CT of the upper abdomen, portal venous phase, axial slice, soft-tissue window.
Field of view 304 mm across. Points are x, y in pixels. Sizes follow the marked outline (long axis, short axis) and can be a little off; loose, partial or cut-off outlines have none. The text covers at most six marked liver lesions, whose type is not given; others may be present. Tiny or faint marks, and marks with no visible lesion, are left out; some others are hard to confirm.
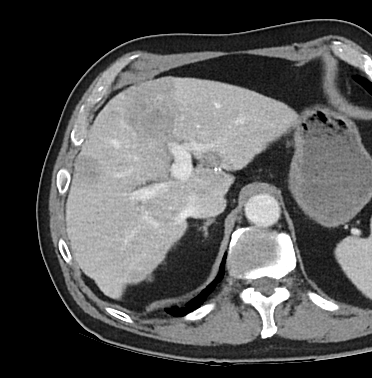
- Findings: This slice shows at least four marked liver lesions. (1) 51 by 45 mm round hypoattenuating lesion in the liver, at (150, 108). (2) Rounded hypoattenuating lesion, 26 by 23 mm, in the right liver lobe, at (88, 171). (3) Oval hypoattenuating focal lesion, 14 by 11 mm, in the liver, at (211, 158). (4) Hypoattenuating focal lesion, in the right hepatic lobe, toward the back, at (134, 275). It is larger on the slices above.
- Appearance: Lesion 1's attenuation is about 90 HU; the adjacent liver is about 115 HU.
- Impression: Multiple liver lesions, up to 5.1 cm here. All are hypoattenuating to the liver.